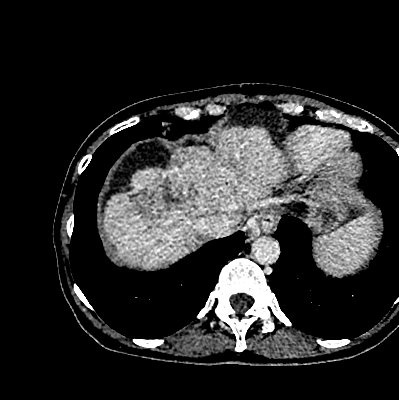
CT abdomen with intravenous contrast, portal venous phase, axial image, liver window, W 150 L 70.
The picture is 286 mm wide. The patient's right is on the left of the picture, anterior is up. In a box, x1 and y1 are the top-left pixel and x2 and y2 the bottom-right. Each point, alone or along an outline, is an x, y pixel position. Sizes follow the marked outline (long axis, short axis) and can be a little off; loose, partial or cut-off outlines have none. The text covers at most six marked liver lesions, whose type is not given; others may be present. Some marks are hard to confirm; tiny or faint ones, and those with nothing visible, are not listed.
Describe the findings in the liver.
A mildly hypoattenuating lesion is seen in the liver.
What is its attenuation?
It measures about 75 HU against about 90 HU in the liver around it.
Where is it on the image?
Position: (161, 192).